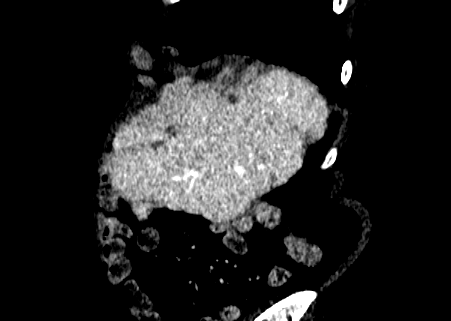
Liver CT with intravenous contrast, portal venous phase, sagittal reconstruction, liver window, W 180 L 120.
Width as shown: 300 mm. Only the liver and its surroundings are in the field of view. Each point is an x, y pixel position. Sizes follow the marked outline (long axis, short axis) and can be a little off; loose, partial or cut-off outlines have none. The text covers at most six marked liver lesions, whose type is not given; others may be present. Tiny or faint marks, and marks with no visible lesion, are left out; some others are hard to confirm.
There is a hypoattenuating lesion in the right lobe. It is hypoattenuating to the liver parenchyma by about 65 HU (80 versus 145 HU). It enhances unevenly, from about 55 to 120 HU. It lies at (236, 71).